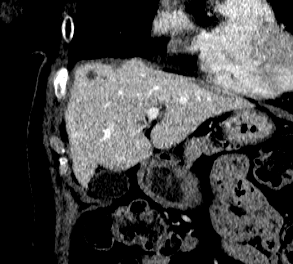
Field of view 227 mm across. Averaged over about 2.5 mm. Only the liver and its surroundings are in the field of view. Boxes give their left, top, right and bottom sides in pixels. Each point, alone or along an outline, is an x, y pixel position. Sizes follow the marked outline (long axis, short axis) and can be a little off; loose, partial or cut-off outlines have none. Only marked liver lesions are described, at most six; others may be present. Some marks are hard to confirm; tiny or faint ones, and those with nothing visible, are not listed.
Portal venous CT of the liver, coronal reconstruction, liver window.
On this image: Hypoattenuating lesion in the right lobe, about 9 mm. At this size it is too small to characterize. Location on the image: left=86, top=70, right=97, bottom=80.
Summary: Hypoattenuating lesion, 9 mm, in the right lobe.